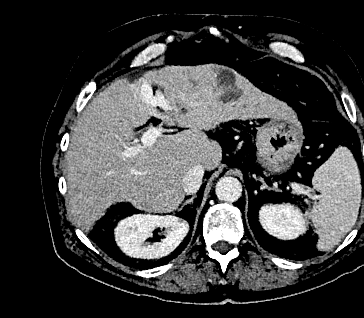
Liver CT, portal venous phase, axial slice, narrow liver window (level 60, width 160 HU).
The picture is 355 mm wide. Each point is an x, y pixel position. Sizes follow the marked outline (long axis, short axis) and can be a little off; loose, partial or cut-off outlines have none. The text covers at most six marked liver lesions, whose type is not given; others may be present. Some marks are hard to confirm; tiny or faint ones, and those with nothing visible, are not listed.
This slice shows at least two marked liver lesions. (1) Oval hypoattenuating, poorly enhancing lesion, 38 by 23 mm, in the left liver lobe, at (225, 79). (2) 6 mm hypoattenuating focal lesion in the liver, at (183, 110). Lesion 2 is too small to characterize. Lesion 1's attenuation is about 35 HU; the adjacent liver is about 80 HU.